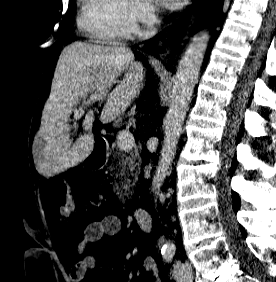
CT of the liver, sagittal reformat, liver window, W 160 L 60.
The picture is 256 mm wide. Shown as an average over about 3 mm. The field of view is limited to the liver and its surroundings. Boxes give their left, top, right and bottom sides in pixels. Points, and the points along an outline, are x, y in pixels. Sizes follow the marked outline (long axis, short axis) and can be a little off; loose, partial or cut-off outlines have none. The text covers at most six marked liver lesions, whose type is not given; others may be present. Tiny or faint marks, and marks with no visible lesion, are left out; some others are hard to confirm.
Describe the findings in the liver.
A hypoattenuating focal lesion is seen in the left hepatic lobe, subcapsular; it measures about 2.0 x 1.0 cm on this plane.
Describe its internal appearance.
It measures about 45 HU against about 70 HU in the liver around it.
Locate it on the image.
Outline: (37, 137) (41, 137) (44, 140) (44, 147) (42, 149) (41, 154) (38, 157) (36, 157) (34, 155) (34, 143).